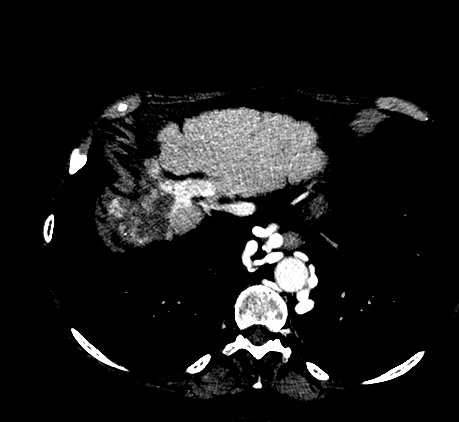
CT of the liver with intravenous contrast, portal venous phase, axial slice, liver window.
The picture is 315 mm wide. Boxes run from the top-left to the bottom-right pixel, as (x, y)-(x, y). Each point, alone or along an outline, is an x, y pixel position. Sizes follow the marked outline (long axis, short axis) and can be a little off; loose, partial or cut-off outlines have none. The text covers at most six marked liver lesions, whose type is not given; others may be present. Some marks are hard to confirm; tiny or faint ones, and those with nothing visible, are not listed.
Hypoattenuating, poorly enhancing lesion in the right lobe. Its attenuation is about 60 HU; the adjacent liver is about 120 HU. Position: (151, 219).